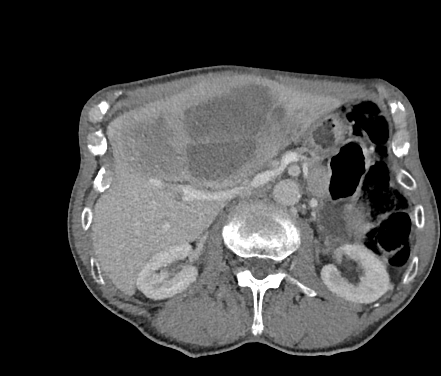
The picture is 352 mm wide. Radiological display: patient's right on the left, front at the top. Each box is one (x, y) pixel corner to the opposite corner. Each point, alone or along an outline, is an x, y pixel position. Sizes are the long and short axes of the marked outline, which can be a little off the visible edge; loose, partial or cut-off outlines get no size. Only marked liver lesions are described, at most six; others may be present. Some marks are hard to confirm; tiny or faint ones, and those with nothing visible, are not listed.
Portal venous liver CT, axial image, soft-tissue window, W 360 L 60.
{"findings": "A lobulated hypoattenuating, poorly enhancing lesion is seen in the liver; it measures about 13.3 x 6.5 cm overall on this slice.", "appearance": "It is hypoattenuating to the liver parenchyma by about 40 HU (45 versus 85 HU). It may consist of adjoining lesions.", "position": "It lies within (121, 83) to (285, 180).", "impression": "Lobulated hypoattenuating, poorly enhancing lesion in the liver, up to 13.3 cm here."}